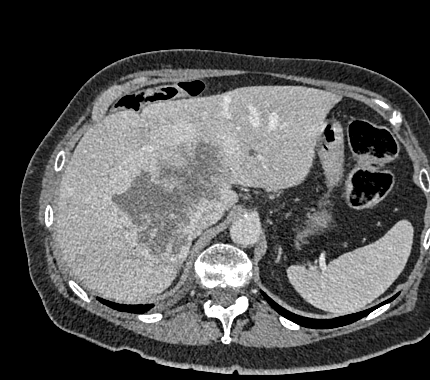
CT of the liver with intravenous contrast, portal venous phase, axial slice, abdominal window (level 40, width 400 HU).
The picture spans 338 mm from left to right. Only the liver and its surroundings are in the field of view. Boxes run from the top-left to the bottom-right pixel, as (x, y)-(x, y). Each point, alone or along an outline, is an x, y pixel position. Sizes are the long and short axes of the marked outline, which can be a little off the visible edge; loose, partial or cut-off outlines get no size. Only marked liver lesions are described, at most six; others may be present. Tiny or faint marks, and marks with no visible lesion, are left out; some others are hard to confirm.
There is a hypoattenuating lesion in the liver, measuring about 10.4 x 7.5 cm. It is hypoattenuating to the liver parenchyma by about 60 HU (55 versus 115 HU). It enhances only in part, measuring from about 15 to 130 HU. Its outline runs through (175, 133) (208, 135) (219, 146) (230, 176) (220, 185) (218, 199) (199, 203) (198, 214) (184, 228) (185, 246) (175, 255) (166, 252) (158, 257) (120, 224) (119, 209) (112, 200) (113, 185) (124, 167) (148, 154) (154, 140).